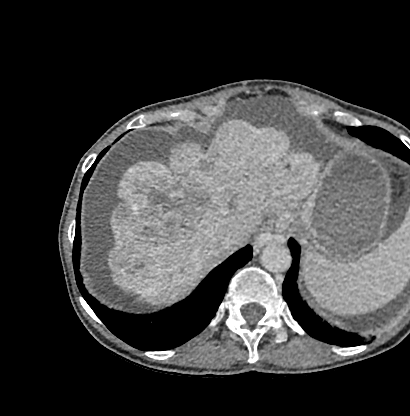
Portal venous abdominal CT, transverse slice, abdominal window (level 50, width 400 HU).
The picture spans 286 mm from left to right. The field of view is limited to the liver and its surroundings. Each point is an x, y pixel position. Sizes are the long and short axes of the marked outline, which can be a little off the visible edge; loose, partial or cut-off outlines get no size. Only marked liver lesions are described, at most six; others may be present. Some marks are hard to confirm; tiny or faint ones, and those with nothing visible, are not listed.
{"findings": "This slice shows a large lobulated hypoattenuating mass lesion mainly in the right lobe.", "appearance": "Its attenuation is about 85 HU; the adjacent liver is about 105 HU. It enhances unevenly, from about 40 to 125 HU. It may consist of adjoining lesions.", "position": "(159, 208).", "impression": "Large lobulated hypoattenuating mass lesion mainly in the right lobe."}